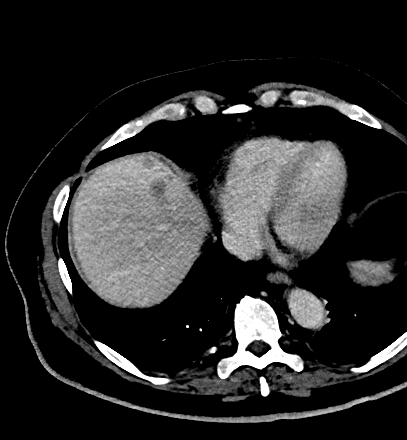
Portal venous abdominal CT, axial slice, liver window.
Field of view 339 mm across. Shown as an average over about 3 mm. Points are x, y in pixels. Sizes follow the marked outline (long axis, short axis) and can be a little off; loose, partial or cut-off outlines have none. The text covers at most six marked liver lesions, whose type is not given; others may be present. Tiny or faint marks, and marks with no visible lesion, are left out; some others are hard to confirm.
- Findings: One marked liver lesion appears as two separate parts on this slice. (1a) Hypoattenuating part mostly in the right hepatic lobe, at (158, 189). It is larger on the slices below. (1b) Hypoattenuating part in the liver, at (148, 162). This slice passes near its upper end.
- Appearance: Part 1a is hypoattenuating to the liver parenchyma by about 35 HU (75 versus 110 HU).